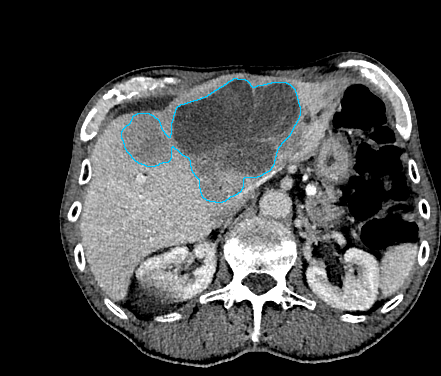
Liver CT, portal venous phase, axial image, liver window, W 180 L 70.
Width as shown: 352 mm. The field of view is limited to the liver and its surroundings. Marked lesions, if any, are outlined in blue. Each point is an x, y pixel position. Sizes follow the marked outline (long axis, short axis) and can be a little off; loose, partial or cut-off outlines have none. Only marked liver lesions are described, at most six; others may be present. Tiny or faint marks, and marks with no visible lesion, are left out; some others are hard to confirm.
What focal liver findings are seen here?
Lobulated poorly enhancing, hypoattenuating lesion in the liver, about 144 x 85 mm overall.
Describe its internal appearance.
It measures about 45 HU against about 90 HU in the liver around it. It could be a cluster of lesions or two adjacent lesions that have merged.